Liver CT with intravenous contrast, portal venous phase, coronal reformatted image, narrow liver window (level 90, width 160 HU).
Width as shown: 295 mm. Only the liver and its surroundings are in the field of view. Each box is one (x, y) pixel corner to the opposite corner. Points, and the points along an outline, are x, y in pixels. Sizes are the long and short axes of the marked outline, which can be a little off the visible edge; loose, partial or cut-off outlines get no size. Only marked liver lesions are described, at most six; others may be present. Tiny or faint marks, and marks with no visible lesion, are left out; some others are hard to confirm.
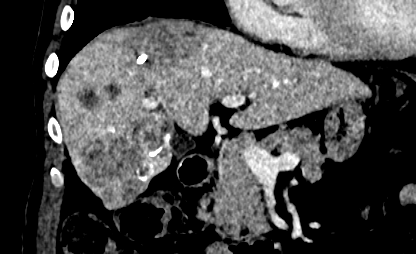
FINDINGS: Four marked liver lesions are seen on this plane. (1) Hypoattenuating lesion, 7.3 x 5.2 cm, mostly in the right hepatic lobe, subcapsular, within (80, 118) to (170, 204). (2) Hypoattenuating mass in the liver, at (167, 45). (3) 1.6 x 1.5 cm hypoattenuating, poorly enhancing lesion in the right hepatic lobe, within (78, 86) to (99, 108). (4) 1.1 x 1.0 cm rounded hypoattenuating, poorly enhancing lesion in the right hepatic lobe, within (105, 83) to (119, 98). Lesion 1 is hypoattenuating to the liver parenchyma by about 25 HU (80 versus 105 HU). It shows heterogeneous contrast enhancement, from about 60 to 110 HU.
IMPRESSION: Multiple liver lesions. All are hypoattenuating to the liver.